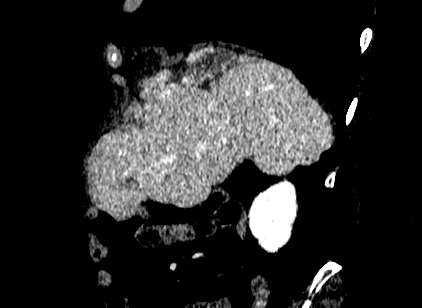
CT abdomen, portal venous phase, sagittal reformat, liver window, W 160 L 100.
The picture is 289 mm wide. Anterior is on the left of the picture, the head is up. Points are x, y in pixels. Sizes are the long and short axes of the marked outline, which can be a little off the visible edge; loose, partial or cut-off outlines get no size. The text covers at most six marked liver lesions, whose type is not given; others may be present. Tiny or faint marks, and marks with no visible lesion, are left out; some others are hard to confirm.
Two marked liver lesions are seen on this plane. (1) Hypoattenuating lesion, in the right hepatic lobe, at (207, 68). (2) Hypoattenuating lesion in the right hepatic lobe, at (130, 179). Lesion 1 measures about 70 HU against about 115 HU in the liver around it. It shows heterogeneous contrast enhancement, from about 45 to 105 HU.